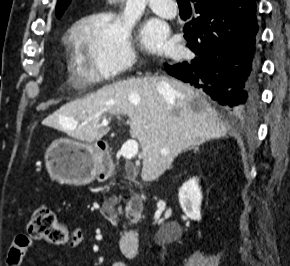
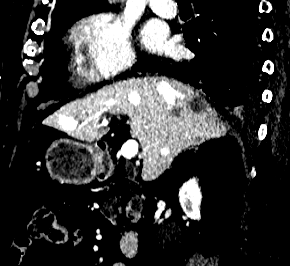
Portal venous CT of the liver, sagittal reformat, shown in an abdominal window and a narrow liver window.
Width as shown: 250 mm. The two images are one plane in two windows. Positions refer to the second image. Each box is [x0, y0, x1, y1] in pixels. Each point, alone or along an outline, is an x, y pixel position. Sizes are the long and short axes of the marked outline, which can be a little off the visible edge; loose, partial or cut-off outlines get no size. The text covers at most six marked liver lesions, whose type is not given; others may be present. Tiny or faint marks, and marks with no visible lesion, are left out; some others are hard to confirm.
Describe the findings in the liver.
Two marked liver lesions are seen on this plane. (1) 16 by 15 mm round poorly enhancing, hypoattenuating lesion in the right liver lobe, toward the back, within [189, 96, 205, 113]. (2) 12 by 11 mm round hypoattenuating focal lesion in the right hepatic lobe, within [169, 105, 181, 116].
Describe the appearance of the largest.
Lesion 1 measures about 45 HU against about 115 HU in the liver around it.